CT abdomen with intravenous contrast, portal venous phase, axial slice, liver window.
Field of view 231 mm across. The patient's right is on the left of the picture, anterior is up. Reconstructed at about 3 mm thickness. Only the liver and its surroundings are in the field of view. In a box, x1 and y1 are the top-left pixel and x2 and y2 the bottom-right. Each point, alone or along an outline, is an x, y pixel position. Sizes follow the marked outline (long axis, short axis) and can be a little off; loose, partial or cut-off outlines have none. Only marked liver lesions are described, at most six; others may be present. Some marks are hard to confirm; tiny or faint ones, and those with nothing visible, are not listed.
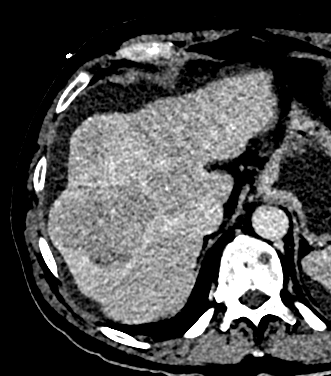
Description: A slightly hypoattenuating lesion is seen in the right liver lobe; it measures about 72 x 54 mm on this slice. It measures about 90 HU against about 105 HU in the liver around it. Position: x1=53 y1=186 x2=155 y2=268.
Conclusion: Slightly hypoattenuating lesion in the right liver lobe, 7.2 cm on this slice.